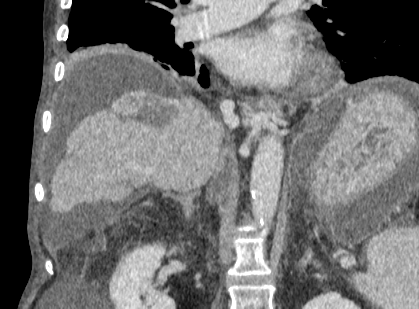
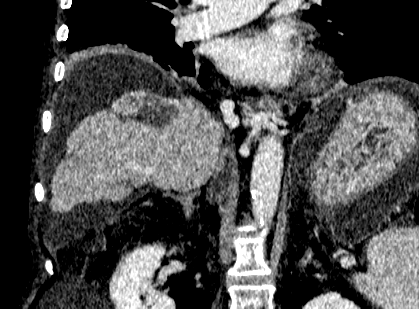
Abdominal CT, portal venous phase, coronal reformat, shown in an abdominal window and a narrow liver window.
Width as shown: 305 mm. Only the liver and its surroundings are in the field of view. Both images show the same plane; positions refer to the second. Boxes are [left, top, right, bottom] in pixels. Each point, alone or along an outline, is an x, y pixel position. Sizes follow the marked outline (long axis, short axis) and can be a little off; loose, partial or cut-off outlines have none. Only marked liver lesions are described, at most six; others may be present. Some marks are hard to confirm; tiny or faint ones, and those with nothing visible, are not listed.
FINDINGS: A hypoattenuating mass lesion is seen in the right liver lobe; it measures about 47 by 26 mm on this plane. It measures about 55 HU against about 100 HU in the liver around it. It is partially enhancing, ranging from about 25 to 105 HU. Location on the image: [114, 91, 178, 128].
Summary: Hypoattenuating mass lesion in the right liver lobe, 4.7 cm on this plane.